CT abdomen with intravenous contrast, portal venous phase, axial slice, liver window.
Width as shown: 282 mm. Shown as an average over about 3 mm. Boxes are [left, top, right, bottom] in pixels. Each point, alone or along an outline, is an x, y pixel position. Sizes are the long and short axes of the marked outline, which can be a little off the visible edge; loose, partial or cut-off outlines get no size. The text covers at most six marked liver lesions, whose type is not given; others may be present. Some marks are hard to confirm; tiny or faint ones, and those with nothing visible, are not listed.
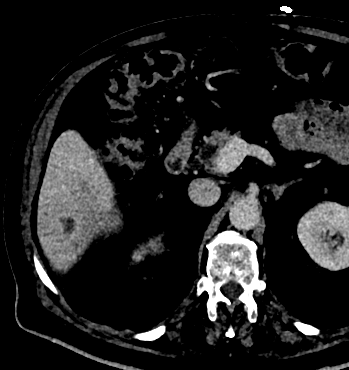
- Findings: One marked liver lesion appears as two separate parts on this slice. (1a) Mildly hypoattenuating part, in the right liver lobe, at (93, 219). It is larger on the slices above. (1b) Oval hypoattenuating part in the right hepatic lobe, at (69, 225). This slice passes near its lower end.
- Appearance: Part 1a is hypoattenuating to the liver parenchyma by about 15 HU (75 versus 90 HU). It may consist of adjoining lesions.